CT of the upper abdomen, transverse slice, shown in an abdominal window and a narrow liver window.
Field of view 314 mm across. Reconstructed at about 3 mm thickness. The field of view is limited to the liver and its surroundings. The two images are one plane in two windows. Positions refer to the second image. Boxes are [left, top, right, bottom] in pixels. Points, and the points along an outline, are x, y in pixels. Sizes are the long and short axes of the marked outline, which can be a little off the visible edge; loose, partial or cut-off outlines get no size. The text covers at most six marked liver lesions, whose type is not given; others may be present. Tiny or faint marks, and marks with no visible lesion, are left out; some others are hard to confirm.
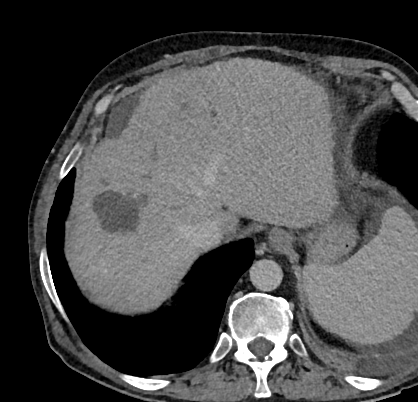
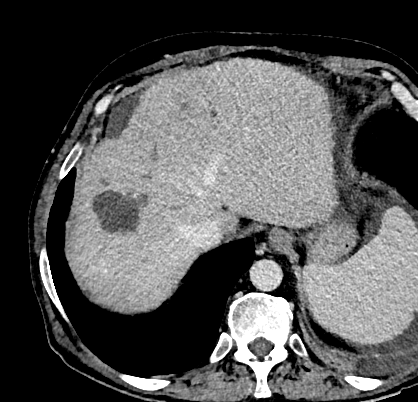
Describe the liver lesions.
There is a hypoattenuating focal lesion in the right lobe, measuring about 42 by 31 mm.
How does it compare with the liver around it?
It measures about 10 HU against about 70 HU in the liver around it. Its margin is well defined.
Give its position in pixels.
Its outline runs through 109,191 122,195 130,194 132,197 136,197 141,194 146,196 147,200 145,204 139,208 138,222 133,230 128,230 124,232 110,232 102,228 92,208 92,203 94,198 99,194.